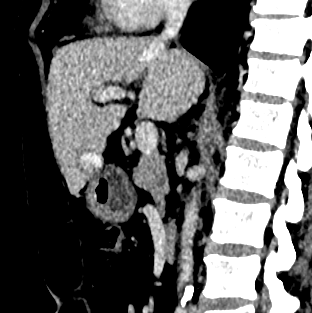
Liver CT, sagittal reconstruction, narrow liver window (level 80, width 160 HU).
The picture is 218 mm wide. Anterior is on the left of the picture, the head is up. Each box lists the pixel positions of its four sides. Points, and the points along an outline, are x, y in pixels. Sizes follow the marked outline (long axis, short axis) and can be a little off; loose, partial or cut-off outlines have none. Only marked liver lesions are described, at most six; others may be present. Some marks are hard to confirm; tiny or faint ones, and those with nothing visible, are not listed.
{"findings": "This plane shows a hyperattenuating lesion in the left liver lobe, about 16 by 14 mm.", "appearance": "It measures about 135 HU against about 100 HU in the liver around it.", "position": "Its outline runs through (86, 152) (94, 152) (98, 154) (101, 157) (101, 165) (94, 169) (84, 169) (83, 164) (81, 163) (81, 159) (82, 154).", "impression": "Hyperattenuating lesion in the left liver lobe, 1.6 cm on this plane."}